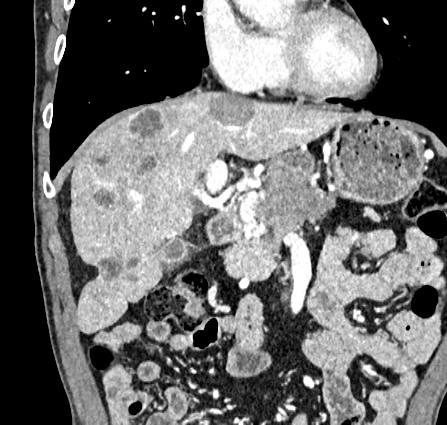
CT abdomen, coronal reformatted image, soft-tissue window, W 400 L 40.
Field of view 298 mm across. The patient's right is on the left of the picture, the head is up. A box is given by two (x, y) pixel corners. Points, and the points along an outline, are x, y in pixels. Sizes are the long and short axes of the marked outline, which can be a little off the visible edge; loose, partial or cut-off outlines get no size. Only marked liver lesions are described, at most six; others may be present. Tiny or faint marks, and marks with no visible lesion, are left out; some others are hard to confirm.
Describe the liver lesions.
This plane shows seven marked liver lesions. (1) Oval hypoattenuating lesion, 3.1 x 2.0 cm, mostly in the left hepatic lobe, outline (218, 95) (235, 96) (236, 98) (245, 99) (246, 101) (251, 102) (253, 108) (251, 118) (242, 125) (223, 124) (218, 119) (213, 118) (209, 113) (209, 102) (214, 96). (2) 2.2 x 1.8 cm hypoattenuating lesion in the liver, outline (144, 110) (158, 111) (161, 128) (152, 136) (140, 137) (131, 130) (131, 123) (134, 117). (3) Hypoattenuating lesion in the right lobe, at (110, 268). (4) 1.4 x 1.2 cm round hypoattenuating lesion in the right hepatic lobe, outline (101, 189) (106, 189) (107, 191) (112, 192) (113, 200) (109, 205) (105, 206) (97, 203) (94, 195). (5) 1.2 x 0.9 cm hypoattenuating lesion in the liver, outline (144, 158) (152, 158) (154, 161) (154, 166) (144, 172) (140, 172) (139, 165). (6) Hypoattenuating lesion, 0.8 x 0.6 cm, in the right hepatic lobe, outline (99, 156) (105, 156) (107, 159) (104, 164) (97, 163) (96, 159).
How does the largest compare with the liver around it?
Lesion 1 is hypoattenuating to the liver parenchyma by about 55 HU (90 versus 145 HU). It is well defined.